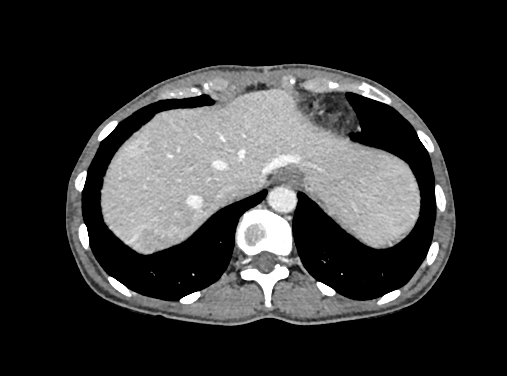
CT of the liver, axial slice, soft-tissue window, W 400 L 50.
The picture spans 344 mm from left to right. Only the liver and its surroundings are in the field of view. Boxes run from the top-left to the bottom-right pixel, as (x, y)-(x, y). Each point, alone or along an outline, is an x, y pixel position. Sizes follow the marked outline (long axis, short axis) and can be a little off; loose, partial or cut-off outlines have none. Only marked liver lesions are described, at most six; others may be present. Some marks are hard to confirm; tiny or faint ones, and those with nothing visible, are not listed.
On this image: There is a hypoattenuating lesion in the right liver lobe, posteriorly, subcapsular. It is hypoattenuating to the liver parenchyma by about 20 HU (120 versus 140 HU). It could be a cluster of lesions or two adjacent lesions that have merged. It lies at (151, 236).
Summary: Hypoattenuating lesion in the right liver lobe.